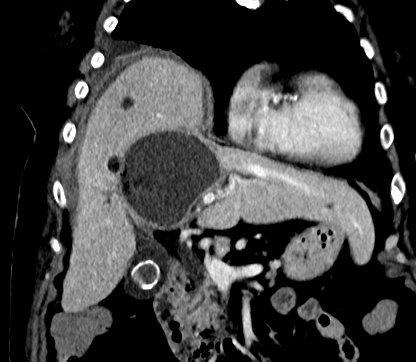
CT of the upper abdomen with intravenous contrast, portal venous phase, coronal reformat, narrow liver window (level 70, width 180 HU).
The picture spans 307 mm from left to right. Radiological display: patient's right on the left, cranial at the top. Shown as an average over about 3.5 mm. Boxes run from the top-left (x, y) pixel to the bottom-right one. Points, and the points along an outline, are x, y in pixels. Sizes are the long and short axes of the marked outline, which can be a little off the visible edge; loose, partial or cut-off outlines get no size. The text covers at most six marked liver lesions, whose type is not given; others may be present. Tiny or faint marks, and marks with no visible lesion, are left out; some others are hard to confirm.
This plane shows three marked areas, which belong to two liver lesions. (1a) 7.5 x 7.0 cm round hypoattenuating part in the liver, within (122, 131) to (220, 222). (1b) Round hypoattenuating part, 1.2 x 1.0 cm, in the right liver lobe, within (108, 156) to (120, 171). (2) Round hypoattenuating focal lesion, 1.0 x 0.9 cm, in the liver, within (121, 98) to (132, 109). Part 1a's attenuation is about 20 HU; the adjacent liver is about 85 HU.